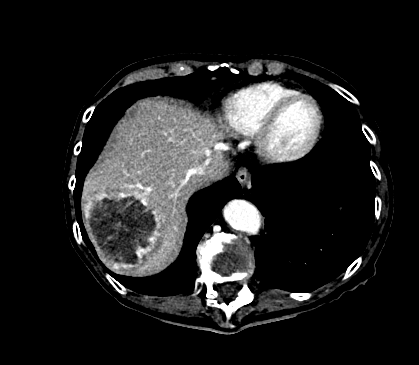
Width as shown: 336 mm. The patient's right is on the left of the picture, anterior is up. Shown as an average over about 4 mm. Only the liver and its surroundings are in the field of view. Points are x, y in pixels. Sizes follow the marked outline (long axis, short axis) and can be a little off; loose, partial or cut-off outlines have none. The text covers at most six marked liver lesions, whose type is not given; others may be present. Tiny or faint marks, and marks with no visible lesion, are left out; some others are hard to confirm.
Liver CT, axial slice, liver window, W 200 L 110.
Hypoattenuating lesion in the right lobe. Its attenuation is about 55 HU; the adjacent liver is about 125 HU. It is well circumscribed. Location on the image: (121, 228).